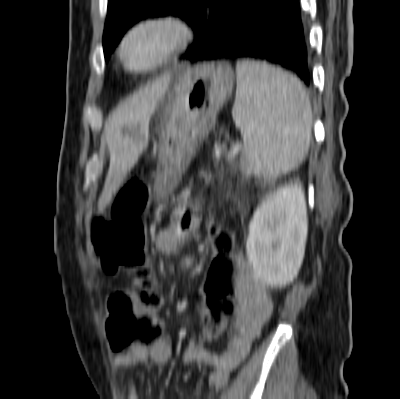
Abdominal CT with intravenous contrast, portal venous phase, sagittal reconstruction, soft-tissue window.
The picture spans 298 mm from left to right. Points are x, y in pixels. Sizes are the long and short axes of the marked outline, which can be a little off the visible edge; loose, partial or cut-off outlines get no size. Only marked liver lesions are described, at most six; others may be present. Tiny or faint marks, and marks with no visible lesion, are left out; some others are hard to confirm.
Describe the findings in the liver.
Hypoattenuating, poorly enhancing lesion in the left liver lobe, about 18 by 17 mm.
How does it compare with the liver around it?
It measures about 60 HU against about 95 HU in the liver around it.